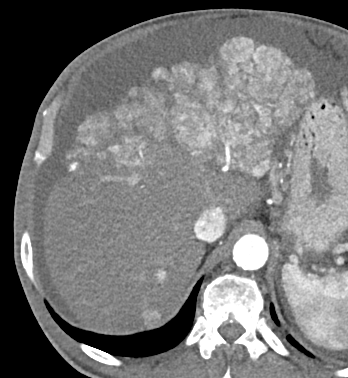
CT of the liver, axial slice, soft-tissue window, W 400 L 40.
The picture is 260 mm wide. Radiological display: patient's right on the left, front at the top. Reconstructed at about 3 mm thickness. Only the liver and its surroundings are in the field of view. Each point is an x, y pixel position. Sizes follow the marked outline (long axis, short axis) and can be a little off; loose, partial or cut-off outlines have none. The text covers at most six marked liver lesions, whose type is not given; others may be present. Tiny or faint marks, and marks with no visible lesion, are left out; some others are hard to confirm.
- Findings: This slice shows three marked liver lesions. (1) Lobulated hyperattenuating lesion, 191 x 101 mm overall, in the liver, at (228, 111). (2) 17 x 14 mm rounded hyperattenuating focal lesion in the right lobe, toward the back, subcapsular, at (150, 317). (3) 10 x 9 mm round hyperattenuating lesion in the right lobe, posteriorly, at (161, 275).
- Appearance: Lesion 1 measures about 85 HU against about 30 HU in the liver around it. Its attenuation is heterogeneous, from about 40 to 135 HU. Its outline is notched, as when neighboring lesions touch.
- Impression: Three liver lesions in both lobes, the largest 19.1 cm on this slice. All are hyperattenuating to the liver.